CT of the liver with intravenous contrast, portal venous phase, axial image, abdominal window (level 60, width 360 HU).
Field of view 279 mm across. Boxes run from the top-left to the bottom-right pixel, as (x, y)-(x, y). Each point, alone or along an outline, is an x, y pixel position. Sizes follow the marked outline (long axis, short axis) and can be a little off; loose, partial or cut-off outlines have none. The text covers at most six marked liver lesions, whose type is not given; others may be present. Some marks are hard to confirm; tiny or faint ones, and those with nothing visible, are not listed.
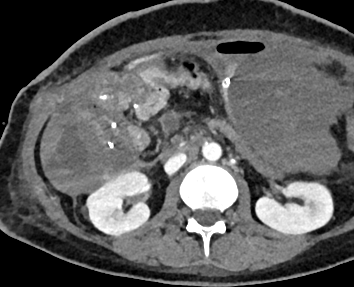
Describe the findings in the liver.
Large mass in the right lobe.
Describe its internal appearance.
It is partially enhancing, ranging from about 20 to 75 HU.
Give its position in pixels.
Position: (74, 154).